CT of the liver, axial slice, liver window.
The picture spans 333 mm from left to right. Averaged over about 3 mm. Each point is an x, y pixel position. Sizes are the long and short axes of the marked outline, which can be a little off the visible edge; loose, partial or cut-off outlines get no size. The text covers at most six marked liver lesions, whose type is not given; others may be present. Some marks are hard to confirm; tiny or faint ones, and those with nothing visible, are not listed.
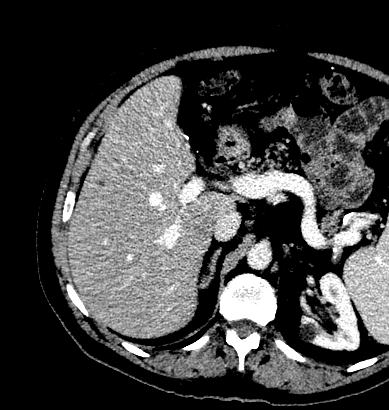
- Findings: A hypoattenuating lesion is seen in the right liver lobe; it measures about 7 mm on this slice.
- Position: (101, 182).
- Impression: Hypoattenuating lesion in the right liver lobe, 7 mm on this slice.